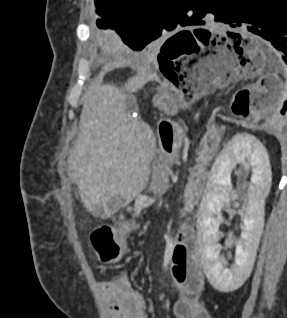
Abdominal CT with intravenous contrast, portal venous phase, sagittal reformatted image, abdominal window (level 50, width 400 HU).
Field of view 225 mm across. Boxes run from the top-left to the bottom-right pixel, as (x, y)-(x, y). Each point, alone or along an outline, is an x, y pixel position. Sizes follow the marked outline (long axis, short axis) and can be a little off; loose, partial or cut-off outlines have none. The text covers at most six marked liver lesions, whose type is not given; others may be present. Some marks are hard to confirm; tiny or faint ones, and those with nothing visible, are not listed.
This plane shows two marked liver lesions. (1) 1.5 x 1.1 cm ovoid hypoattenuating, poorly enhancing lesion in the liver, within (107, 195)-(124, 209). (2) Hypoattenuating focal lesion in the liver, at (98, 207). Lesion 1 measures about 50 HU against about 85 HU in the liver around it.